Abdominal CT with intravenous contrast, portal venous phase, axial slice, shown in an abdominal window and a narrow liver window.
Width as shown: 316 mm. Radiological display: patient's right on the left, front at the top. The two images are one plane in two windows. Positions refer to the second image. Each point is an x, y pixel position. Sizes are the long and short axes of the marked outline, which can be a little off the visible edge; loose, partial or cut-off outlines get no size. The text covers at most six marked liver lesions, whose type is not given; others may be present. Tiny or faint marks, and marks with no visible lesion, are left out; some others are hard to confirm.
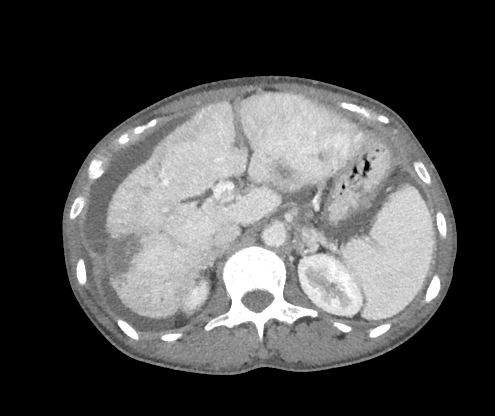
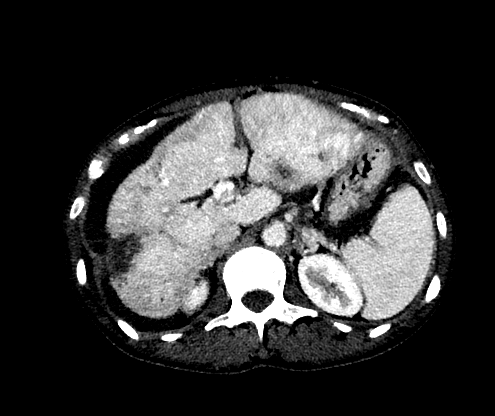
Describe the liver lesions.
This slice shows four marked liver lesions. (1) Ovoid hypoattenuating mass lesion, 34 x 21 mm, in the right hepatic lobe, at (121, 252). (2) Oval hypoattenuating focal lesion, 17 x 12 mm, in the liver, at (281, 170). (3) Hypoattenuating focal lesion in the left hepatic lobe, at (324, 156). (4) Hypoattenuating lesion, 5 mm, in the right hepatic lobe, at (145, 189). Lesion 4 is too small to characterize.
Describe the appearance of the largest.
Lesion 1 is hypoattenuating to the liver parenchyma by about 95 HU (60 versus 155 HU).